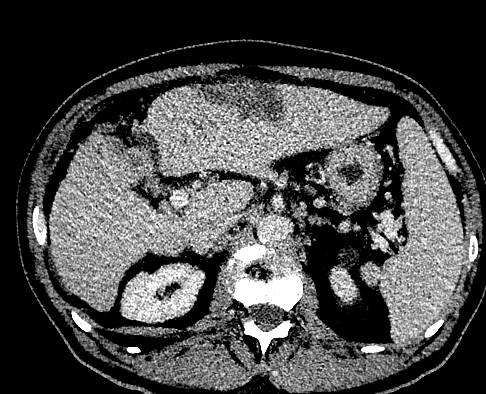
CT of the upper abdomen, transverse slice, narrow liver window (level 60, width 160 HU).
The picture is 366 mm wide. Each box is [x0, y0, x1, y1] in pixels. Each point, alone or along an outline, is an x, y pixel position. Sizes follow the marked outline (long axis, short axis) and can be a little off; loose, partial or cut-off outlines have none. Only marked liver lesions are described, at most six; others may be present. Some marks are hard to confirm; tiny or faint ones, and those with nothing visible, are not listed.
One marked liver lesion appears as two separate parts on this slice. (1a) Large hypoattenuating part, in the left hepatic lobe, abutting the liver capsule, at (251, 97). It is larger on the slices above. (1b) Hypoattenuating part, in the right lobe, abutting the liver capsule, at (134, 160). This slice passes near its lower end. Part 1a's attenuation is about 40 HU; the adjacent liver is about 80 HU.